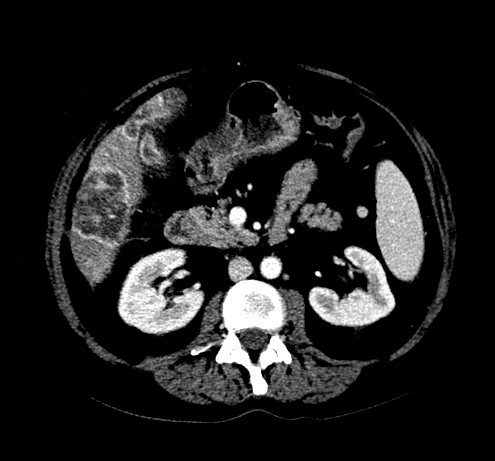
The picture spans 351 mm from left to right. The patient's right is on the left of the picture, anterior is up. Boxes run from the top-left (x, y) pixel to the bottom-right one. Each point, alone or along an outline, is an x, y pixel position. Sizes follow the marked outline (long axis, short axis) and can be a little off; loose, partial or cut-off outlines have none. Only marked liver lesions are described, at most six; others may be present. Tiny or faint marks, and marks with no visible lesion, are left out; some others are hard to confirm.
CT of the liver, axial image, narrow liver window (level 80, width 200 HU).
This slice shows three marked liver lesions. (1) Hypoattenuating mass in the right liver lobe, subcapsular, at (101, 210). This slice passes near its lower end. (2) Focal lesion in the liver, at (169, 100). This slice passes near its lower end. (3) Hypoattenuating lesion in the liver, at (131, 132). Lesion 1 measures about 40 HU against about 80 HU in the liver around it. Its attenuation is heterogeneous, from about 15 to 85 HU.